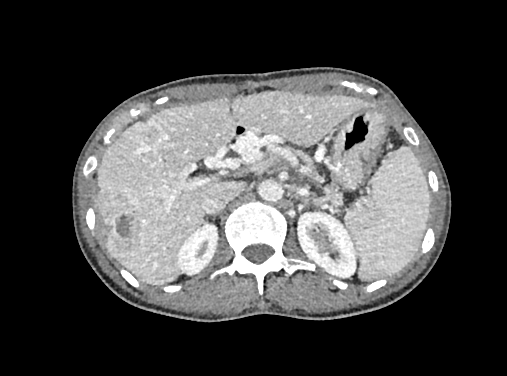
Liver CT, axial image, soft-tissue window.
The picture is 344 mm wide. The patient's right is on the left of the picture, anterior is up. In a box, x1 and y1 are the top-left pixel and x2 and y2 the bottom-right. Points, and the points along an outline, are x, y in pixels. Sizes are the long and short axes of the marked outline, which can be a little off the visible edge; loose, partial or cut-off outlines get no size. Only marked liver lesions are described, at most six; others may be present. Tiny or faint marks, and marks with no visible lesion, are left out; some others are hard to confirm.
A hypoattenuating lesion is seen in the right lobe. It is hypoattenuating to the liver parenchyma by about 80 HU (70 versus 150 HU). It is well defined. It lies at (123, 223).